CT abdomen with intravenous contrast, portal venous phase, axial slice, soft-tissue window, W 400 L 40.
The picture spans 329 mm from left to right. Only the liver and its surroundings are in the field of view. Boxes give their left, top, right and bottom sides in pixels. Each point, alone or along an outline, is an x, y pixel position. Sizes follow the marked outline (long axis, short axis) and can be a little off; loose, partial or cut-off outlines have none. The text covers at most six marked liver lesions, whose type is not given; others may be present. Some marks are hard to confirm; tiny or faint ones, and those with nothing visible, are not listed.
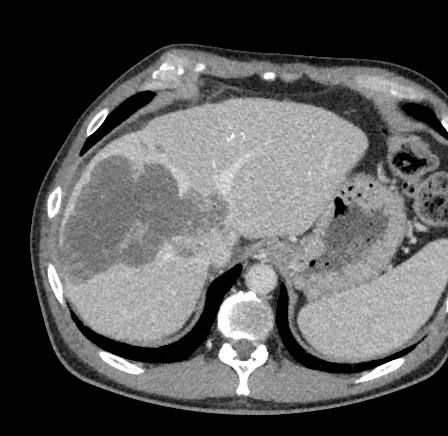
{"findings": "Two marked liver lesions are seen on this slice. (1) Hypoattenuating mass mainly in the right lobe, 13.2 x 8.3 cm overall, within left=56, top=156, right=228, bottom=283. (2) Hypoattenuating focal lesion, in the liver, at (158, 147). It is larger on the slices above.", "appearance": "Lesion 1 is hypoattenuating to the liver parenchyma by about 85 HU (35 versus 120 HU). It enhances only in part, measuring from about 10 to 85 HU. It may consist of adjoining lesions.", "impression": "Multiple liver lesions, up to 13.2 cm here."}